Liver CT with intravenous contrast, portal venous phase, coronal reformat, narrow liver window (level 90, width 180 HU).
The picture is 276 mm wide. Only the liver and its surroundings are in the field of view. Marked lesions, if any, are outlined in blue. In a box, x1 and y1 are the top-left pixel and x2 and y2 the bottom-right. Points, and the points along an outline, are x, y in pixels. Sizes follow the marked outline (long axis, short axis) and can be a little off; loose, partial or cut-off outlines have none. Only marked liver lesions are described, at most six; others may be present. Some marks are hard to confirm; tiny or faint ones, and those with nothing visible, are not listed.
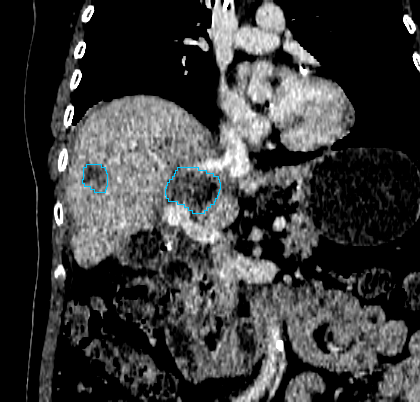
Description: Two marked liver lesions are seen on this plane. (1) 36 x 30 mm rounded hypoattenuating lesion in the liver, at (197, 190). (2) 20 x 16 mm poorly enhancing, hypoattenuating lesion in the right hepatic lobe, at (95, 176). Lesion 1 measures about 45 HU against about 100 HU in the liver around it. It enhances only in part, measuring from about 0 to 80 HU.
Impression: Two liver lesions, the largest 3.6 cm on this plane.